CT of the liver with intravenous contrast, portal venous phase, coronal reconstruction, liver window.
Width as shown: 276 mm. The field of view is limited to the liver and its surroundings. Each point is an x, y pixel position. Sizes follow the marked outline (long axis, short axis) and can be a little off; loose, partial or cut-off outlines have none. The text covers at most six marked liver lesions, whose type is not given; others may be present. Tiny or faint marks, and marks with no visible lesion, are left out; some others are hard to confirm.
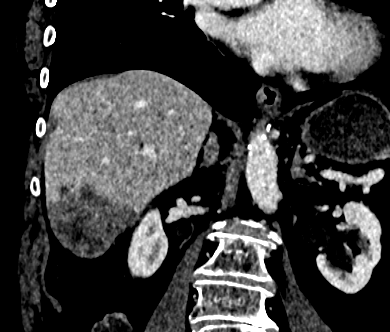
Findings: This plane shows a hypoattenuating mass lesion in the right liver lobe, about 6.0 x 5.0 cm. Its attenuation is about 65 HU; the adjacent liver is about 110 HU.
Summary: Hypoattenuating mass lesion, 6.0 cm, in the right liver lobe.